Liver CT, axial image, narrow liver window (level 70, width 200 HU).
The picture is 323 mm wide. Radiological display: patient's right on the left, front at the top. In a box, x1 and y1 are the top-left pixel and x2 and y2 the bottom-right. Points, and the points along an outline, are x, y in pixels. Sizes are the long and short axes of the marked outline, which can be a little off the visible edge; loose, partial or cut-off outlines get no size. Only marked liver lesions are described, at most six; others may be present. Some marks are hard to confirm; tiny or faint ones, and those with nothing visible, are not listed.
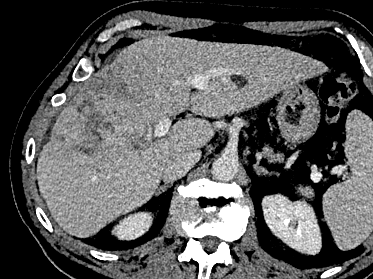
- Findings: At least three marked liver lesions are seen on this slice. (1) Large mildly hypoattenuating mass mostly in the right hepatic lobe, at (92, 122). (2) Hypoattenuating lesion in the right hepatic lobe, at (138, 142). (3) 15 x 11 mm hypoattenuating lesion in the left lobe, within x1=231 y1=75 x2=247 y2=87.
- Appearance: Lesion 1 is hypoattenuating to the liver parenchyma by about 15 HU (65 versus 80 HU). It could be a cluster of lesions or two adjacent lesions that have merged.
- Impression: Multiple liver lesions in both lobes. All are hypoattenuating to the liver.